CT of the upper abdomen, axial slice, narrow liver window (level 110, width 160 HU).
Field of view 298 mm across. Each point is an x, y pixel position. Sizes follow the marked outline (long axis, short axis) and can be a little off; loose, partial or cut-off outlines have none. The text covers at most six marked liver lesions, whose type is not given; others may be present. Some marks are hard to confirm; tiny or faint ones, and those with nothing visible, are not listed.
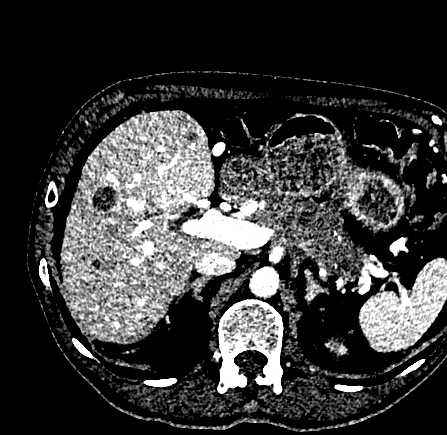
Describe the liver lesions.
At least two marked liver lesions are seen on this slice. (1) Rounded hypoattenuating focal lesion, 17 x 14 mm, in the right hepatic lobe, at (105, 198). (2) Hypoattenuating focal lesion, in the liver, at (192, 135).
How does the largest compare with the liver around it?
Lesion 1 is hypoattenuating to the liver parenchyma by about 80 HU (50 versus 130 HU). It is well circumscribed.